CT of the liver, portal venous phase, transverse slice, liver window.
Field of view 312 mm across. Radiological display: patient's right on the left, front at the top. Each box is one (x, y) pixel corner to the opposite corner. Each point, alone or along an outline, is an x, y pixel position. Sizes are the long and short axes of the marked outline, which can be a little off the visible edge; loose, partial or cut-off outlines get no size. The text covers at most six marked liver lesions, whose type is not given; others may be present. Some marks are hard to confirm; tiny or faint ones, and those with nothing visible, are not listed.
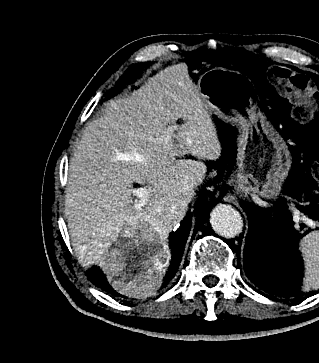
FINDINGS: Hypoattenuating lesion in the right liver lobe, subcapsular, about 7.9 x 6.3 cm. It is hypoattenuating to the liver parenchyma by about 20 HU (80 versus 100 HU). It shows heterogeneous contrast enhancement, from about 45 to 110 HU. Outline: 135,217 146,217 150,219 164,232 166,237 167,267 162,274 161,280 156,290 152,294 144,297 127,294 116,288 104,268 104,254 114,240 113,232 115,228 122,222.
IMPRESSION: Hypoattenuating lesion in the right liver lobe, 7.9 cm on this slice.